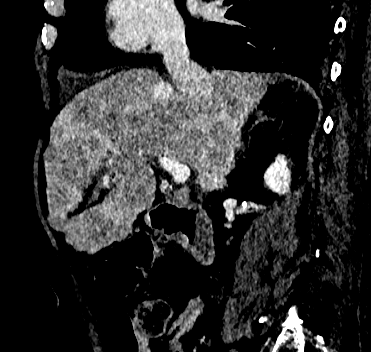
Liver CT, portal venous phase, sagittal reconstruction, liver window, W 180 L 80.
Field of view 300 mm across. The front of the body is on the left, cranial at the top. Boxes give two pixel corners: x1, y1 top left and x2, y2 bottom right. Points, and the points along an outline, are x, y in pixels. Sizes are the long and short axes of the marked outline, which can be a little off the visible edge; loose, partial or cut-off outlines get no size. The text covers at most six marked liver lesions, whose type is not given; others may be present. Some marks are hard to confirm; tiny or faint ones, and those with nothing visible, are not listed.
This plane shows at least 12 marked areas that join into one lesion outside it. (1a) Large lobulated hypoattenuating part in the liver, at (152, 128). (1b) Large mildly hypoattenuating part mainly in the left lobe, at (88, 111). (1c) Hypoattenuating part in the left lobe, at (64, 162). (1d) Hypoattenuating part, 3.0 x 2.2 cm, in the liver, within x1=87 y1=213 x2=121 y2=243. (1e) Hypoattenuating part, mainly in the right lobe, at (225, 94). (1f) Lobulated hypoattenuating part in the liver, at (221, 135). Part 1a's attenuation is about 65 HU; the adjacent liver is about 85 HU. Its outline is notched, as when neighboring lesions touch.